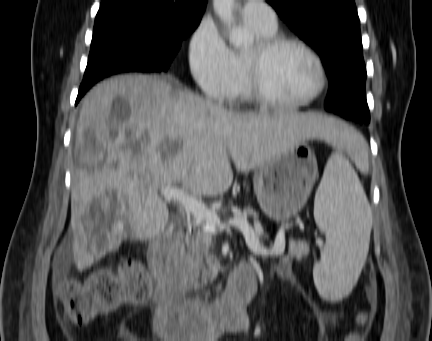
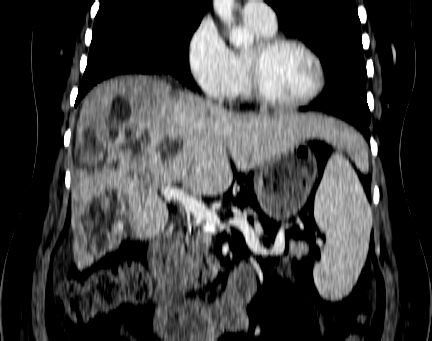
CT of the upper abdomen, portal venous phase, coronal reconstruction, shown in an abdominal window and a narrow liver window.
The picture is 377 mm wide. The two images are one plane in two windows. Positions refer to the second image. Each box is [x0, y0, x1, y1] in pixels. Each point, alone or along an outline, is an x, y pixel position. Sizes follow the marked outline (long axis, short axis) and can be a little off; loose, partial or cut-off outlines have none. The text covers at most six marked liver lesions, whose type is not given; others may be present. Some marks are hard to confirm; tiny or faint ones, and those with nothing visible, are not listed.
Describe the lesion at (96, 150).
Large hypoattenuating mass in the right lobe. Its attenuation is about 45 HU; the adjacent liver is about 75 HU. It is partially enhancing, ranging from about 15 to 75 HU. It could be a cluster of lesions or two adjacent lesions that have merged.
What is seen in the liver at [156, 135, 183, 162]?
Hypoattenuating, poorly enhancing focal lesion in the liver, about 26 x 22 mm. It is hypoattenuating to the liver parenchyma by about 45 HU (40 versus 85 HU).
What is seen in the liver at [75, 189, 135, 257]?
Hypoattenuating mass lesion in the right hepatic lobe, about 66 x 53 mm. It is hypoattenuating to the liver parenchyma by about 40 HU (40 versus 80 HU). It is partially enhancing, ranging from about 15 to 75 HU.